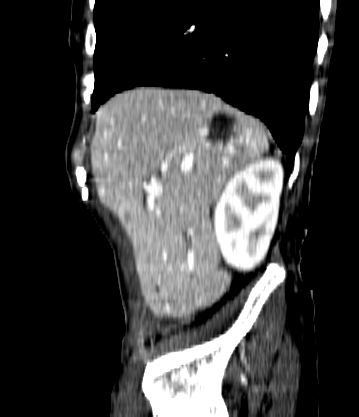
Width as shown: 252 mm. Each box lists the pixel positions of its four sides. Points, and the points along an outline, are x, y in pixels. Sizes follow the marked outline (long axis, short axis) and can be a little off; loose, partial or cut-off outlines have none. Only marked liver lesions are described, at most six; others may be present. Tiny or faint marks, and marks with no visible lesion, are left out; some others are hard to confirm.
CT of the upper abdomen, sagittal reformat, liver window, W 180 L 100.
This plane shows a hypoattenuating lesion in the right liver lobe, toward the back, about 26 by 21 mm. Its attenuation is about 40 HU; the adjacent liver is about 120 HU. It is heterogeneous, ranging from about 20 to 70 HU. Its edge follows (219, 111) (223, 111) (224, 114) (234, 114) (234, 117) (236, 118) (235, 134) (231, 135) (231, 138) (228, 139) (228, 142) (209, 142) (208, 132) (212, 114) (218, 114).